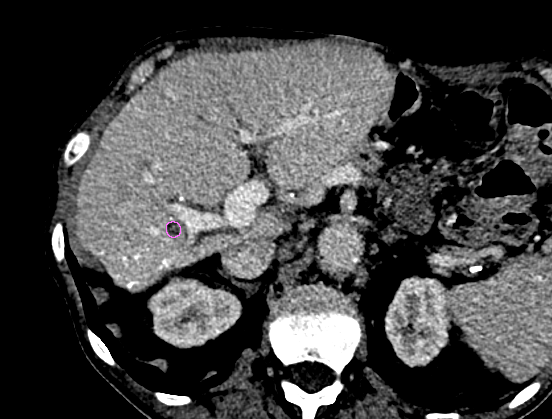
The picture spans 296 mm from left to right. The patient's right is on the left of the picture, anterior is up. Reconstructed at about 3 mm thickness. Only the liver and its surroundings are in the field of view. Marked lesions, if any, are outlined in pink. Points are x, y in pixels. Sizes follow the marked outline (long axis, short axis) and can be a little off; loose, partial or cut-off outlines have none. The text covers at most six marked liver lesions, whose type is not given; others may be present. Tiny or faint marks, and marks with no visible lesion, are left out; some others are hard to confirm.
Liver CT, axial slice, narrow liver window (level 90, width 150 HU).
- Findings: A hypoattenuating lesion is seen in the right liver lobe; it measures about 0.8 cm on this slice. At this size it is too small to characterize.
- Impression: Hypoattenuating lesion, 8 mm, in the right liver lobe.